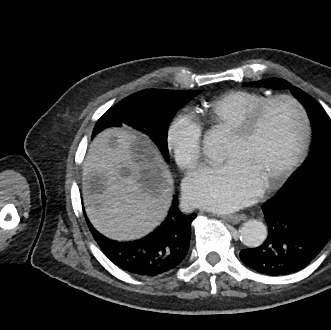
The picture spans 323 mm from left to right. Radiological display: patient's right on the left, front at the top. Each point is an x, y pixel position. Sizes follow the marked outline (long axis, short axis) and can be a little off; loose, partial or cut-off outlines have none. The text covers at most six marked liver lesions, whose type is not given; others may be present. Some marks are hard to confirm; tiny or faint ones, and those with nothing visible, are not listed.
Portal venous CT of the liver, transverse slice, soft-tissue window.
FINDINGS: This slice shows four marked liver lesions. (1) Hypoattenuating lesion, 6.0 x 4.1 cm, mainly in the right lobe, at (145, 166). (2) 2.5 x 2.4 cm hypoattenuating focal lesion in the right hepatic lobe, at (95, 183). (3) Hypoattenuating lesion, 1.2 x 1.2 cm, in the right hepatic lobe, at (112, 142). (4) 0.5 cm hypoattenuating focal lesion in the right liver lobe, at (96, 204). At this size, lesion 4 is too small to characterize. Lesion 1 measures about 25 HU against about 75 HU in the liver around it.
Conclusion: Multiple liver lesions in the right lobe, up to 6.0 cm here. All are hypoattenuating to the liver.